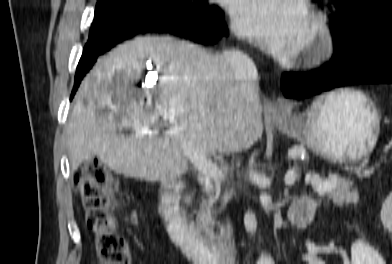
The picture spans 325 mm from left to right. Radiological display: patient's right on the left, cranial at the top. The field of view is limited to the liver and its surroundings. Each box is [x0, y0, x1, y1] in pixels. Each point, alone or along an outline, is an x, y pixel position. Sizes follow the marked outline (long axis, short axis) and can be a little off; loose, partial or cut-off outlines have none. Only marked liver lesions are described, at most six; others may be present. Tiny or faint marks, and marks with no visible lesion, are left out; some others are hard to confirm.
CT of the liver with intravenous contrast, portal venous phase, coronal reformatted image, soft-tissue window, W 400 L 50.
On this image: This plane shows a large lobulated heterogeneous mass in the right hepatic lobe. It is heterogeneous, ranging from about 20 to 200 HU. It may consist of adjoining lesions. It contains markedly hyperattenuating material (over 1000 HU) at (152, 76). It lies at (117, 93).
Impression: Large lobulated heterogeneous mass in the right hepatic lobe.